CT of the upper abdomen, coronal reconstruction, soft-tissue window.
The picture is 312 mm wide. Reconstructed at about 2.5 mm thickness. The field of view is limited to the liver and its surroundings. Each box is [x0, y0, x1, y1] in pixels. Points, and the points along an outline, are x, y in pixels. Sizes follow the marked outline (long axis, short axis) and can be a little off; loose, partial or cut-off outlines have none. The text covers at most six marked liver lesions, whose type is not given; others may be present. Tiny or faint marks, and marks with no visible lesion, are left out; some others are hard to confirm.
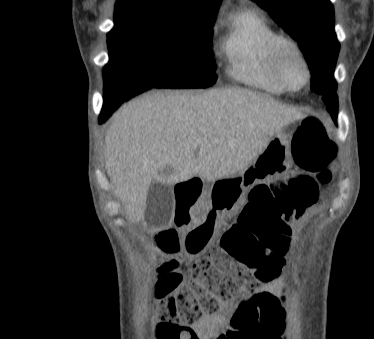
Findings: This plane shows a hypoattenuating focal lesion in the liver, about 14 by 12 mm. It measures about 50 HU against about 90 HU in the liver around it. Its edge follows 165,164 170,164 174,168 173,174 168,176 167,178 164,178 158,173 159,169.
IMPRESSION: Hypoattenuating focal lesion in the liver, up to 1.4 cm here.